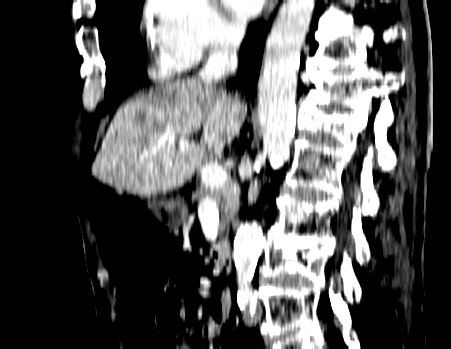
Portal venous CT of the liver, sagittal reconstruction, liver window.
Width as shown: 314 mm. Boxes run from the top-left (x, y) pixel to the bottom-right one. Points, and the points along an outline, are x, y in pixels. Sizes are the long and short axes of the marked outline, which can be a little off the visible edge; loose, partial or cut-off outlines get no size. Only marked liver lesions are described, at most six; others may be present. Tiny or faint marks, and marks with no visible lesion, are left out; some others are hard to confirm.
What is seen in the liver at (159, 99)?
Hypoattenuating focal lesion in the left hepatic lobe. It measures about 85 HU against about 105 HU in the liver around it.
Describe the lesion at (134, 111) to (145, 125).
Hypoattenuating focal lesion in the left lobe, about 11 x 8 mm. It is hypoattenuating to the liver parenchyma by about 30 HU (75 versus 105 HU).